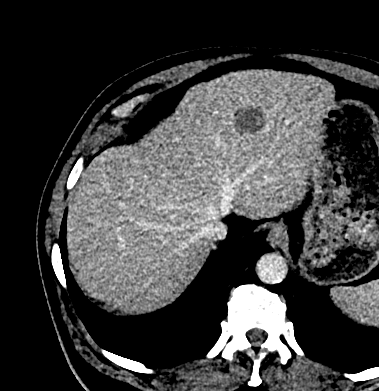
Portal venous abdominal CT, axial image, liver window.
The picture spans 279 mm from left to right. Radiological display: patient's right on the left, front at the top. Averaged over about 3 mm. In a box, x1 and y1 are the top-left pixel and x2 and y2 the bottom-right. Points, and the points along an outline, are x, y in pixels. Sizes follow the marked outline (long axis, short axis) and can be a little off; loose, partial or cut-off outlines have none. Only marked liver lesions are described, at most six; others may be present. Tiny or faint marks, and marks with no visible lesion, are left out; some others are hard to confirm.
On this image: Poorly enhancing, hypoattenuating lesion in the left hepatic lobe, about 24 by 20 mm. Its attenuation is about 40 HU; the adjacent liver is about 85 HU. Its bounding box is x1=234 y1=107 x2=264 y2=132.
Impression: Poorly enhancing, hypoattenuating lesion, 2.4 cm, in the left hepatic lobe.